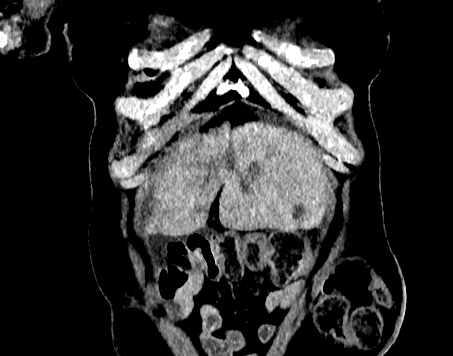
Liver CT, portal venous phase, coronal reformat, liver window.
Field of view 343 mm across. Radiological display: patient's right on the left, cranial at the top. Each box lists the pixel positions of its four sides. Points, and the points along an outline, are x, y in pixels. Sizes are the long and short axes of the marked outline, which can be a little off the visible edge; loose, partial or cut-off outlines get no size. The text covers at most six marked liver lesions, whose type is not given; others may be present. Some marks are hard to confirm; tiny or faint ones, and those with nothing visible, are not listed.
{"findings": "Three marked liver lesions are seen on this plane. (1) Hypoattenuating, poorly enhancing lesion, in the left hepatic lobe, at (250, 177). (2) 1.2 x 1.2 cm hypoattenuating focal lesion in the left hepatic lobe, outline (295, 205) (302, 205) (305, 208) (306, 214) (303, 218) (293, 218) (292, 211). (3) 0.9 x 0.5 cm hypoattenuating focal lesion in the left liver lobe, outline (198, 206) (205, 206) (206, 209) (204, 211) (196, 211) (196, 207).", "appearance": "Lesion 1's attenuation is about 50 HU; the adjacent liver is about 80 HU.", "impression": "Three liver lesions in the left lobe on this plane. All are hypoattenuating to the liver."}